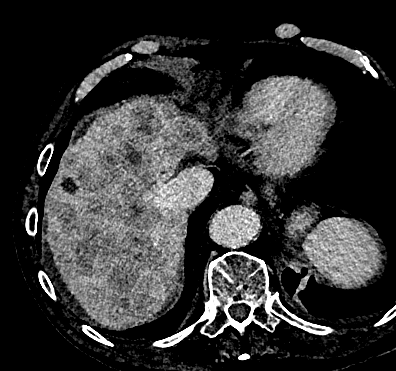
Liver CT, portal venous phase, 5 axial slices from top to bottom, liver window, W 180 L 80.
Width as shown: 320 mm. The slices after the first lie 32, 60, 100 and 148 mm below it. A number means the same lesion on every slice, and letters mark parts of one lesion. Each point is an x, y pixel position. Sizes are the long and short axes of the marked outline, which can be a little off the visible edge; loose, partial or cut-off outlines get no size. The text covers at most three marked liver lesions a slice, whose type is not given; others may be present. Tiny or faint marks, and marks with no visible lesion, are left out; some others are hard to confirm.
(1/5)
There are at least six marked areas on this slice; they are parts of at least two liver lesions. (1a) Large hypoattenuating part in the right lobe, at (135, 267). (1b) Hypoattenuating part, 6.5 x 3.2 cm overall, in the liver, at (147, 118). (1c) Slightly hypoattenuating part, in the right liver lobe, at (101, 184). Part 1a measures about 70 HU against about 90 HU in the liver around it. Its outline is notched, as when neighboring lesions touch.
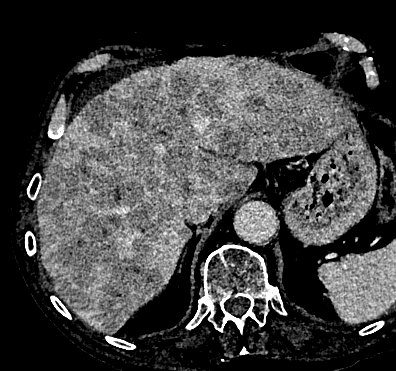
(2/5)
This slice shows at least three marked areas that join into one lesion outside it. (1a) Large hypoattenuating part in the liver, at (153, 111). (1b) Large hypoattenuating part in the right lobe, at (84, 257). (1c) Hypoattenuating part, in the right liver lobe, at (71, 148). Part 1a is hypoattenuating to the liver parenchyma by about 20 HU (70 versus 90 HU). It may consist of adjoining lesions.
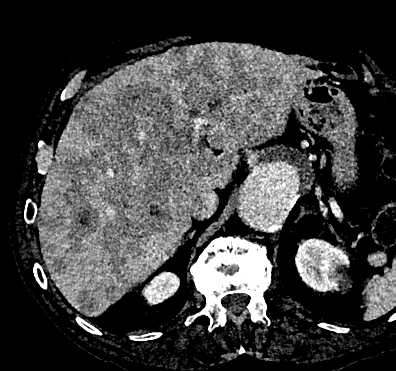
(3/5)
One marked liver lesion appears as four separate parts on this slice. (1a) Large hypoattenuating part in the liver, at (147, 104). (1b) Lobulated faintly hypoattenuating part in the left hepatic lobe, at (250, 133). (1c) Faintly hypoattenuating part in the liver, at (202, 166). Part 1a measures about 70 HU against about 90 HU in the liver around it. Its outline is notched, as when neighboring lesions touch.
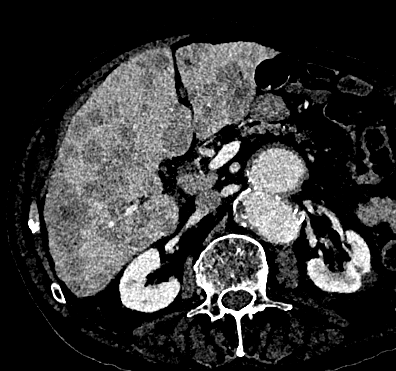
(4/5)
One marked liver lesion appears as at least five separate parts on this slice. (1a) Large hypoattenuating part, mainly in the right lobe, abutting the liver capsule, at (67, 211). (1b) Large lobulated hypoattenuating part in the left hepatic lobe, at (226, 97). (1c) Lobulated hypoattenuating part, in the liver, at (151, 62). Part 1a measures about 75 HU against about 95 HU in the liver around it. It could be a cluster of lesions or two adjacent lesions that have merged.
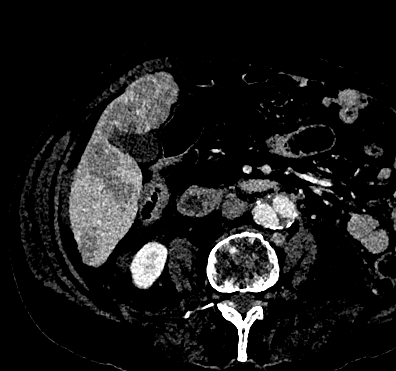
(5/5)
One marked liver lesion appears as three separate parts on this slice. (1a) Large hypoattenuating part in the liver, subcapsular, at (143, 108). It is larger on the slices above. (1b) Lobulated hypoattenuating part, in the right hepatic lobe, at (100, 161). It is larger on the slices above. (1c) Hypoattenuating part in the right hepatic lobe, abutting the liver capsule, at (89, 243). This slice passes near its lower end. Part 1a's attenuation is about 70 HU; the adjacent liver is about 100 HU.
Impression: Marked liver lesions in both lobes; areas that are separate on one slice join above or below it.